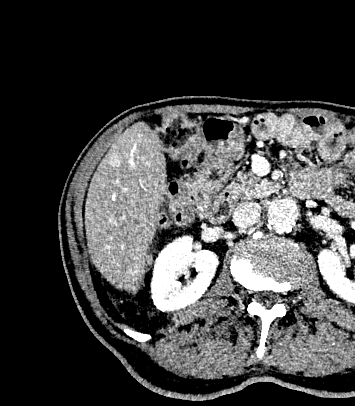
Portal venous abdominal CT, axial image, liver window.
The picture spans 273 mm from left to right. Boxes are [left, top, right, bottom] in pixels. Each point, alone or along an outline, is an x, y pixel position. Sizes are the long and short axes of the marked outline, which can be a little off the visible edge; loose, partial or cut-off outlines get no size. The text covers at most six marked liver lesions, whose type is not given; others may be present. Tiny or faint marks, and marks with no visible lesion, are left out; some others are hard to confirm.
FINDINGS: Hyperattenuating focal lesion in the right hepatic lobe. Location on the image: (115, 163).
Conclusion: Hyperattenuating focal lesion in the right hepatic lobe on this slice.